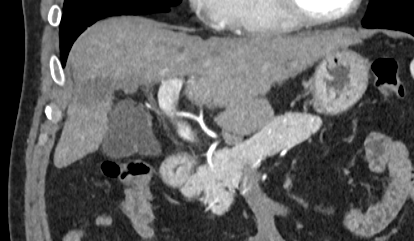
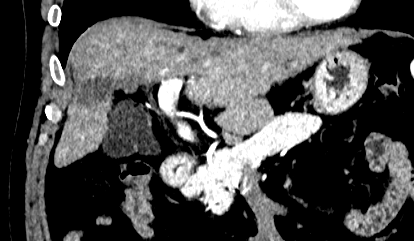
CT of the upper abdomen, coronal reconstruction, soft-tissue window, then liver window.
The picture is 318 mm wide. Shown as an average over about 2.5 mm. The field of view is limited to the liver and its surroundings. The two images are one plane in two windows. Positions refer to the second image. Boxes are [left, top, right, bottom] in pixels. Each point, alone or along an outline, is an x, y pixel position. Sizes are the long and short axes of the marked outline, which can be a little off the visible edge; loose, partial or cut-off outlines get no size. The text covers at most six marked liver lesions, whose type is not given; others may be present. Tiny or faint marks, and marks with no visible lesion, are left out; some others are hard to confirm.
At least two marked liver lesions are seen on this plane. (1) 3.4 x 2.3 cm hypoattenuating mass lesion in the right hepatic lobe, within [74, 76, 116, 107]. (2) Hypoattenuating focal lesion, 0.5 cm, in the liver, within [178, 47, 184, 51]. Lesion 2 is too small to characterize. Lesion 1 measures about 30 HU against about 60 HU in the liver around it.